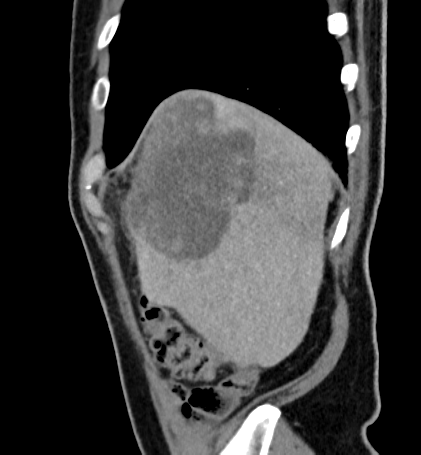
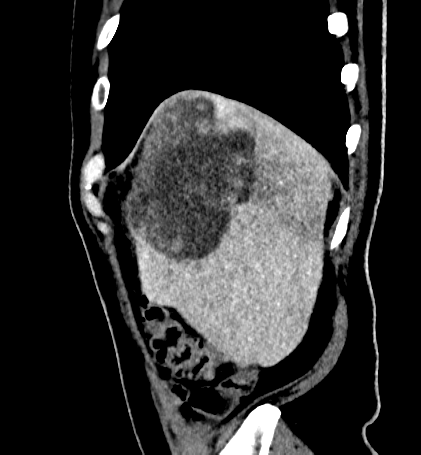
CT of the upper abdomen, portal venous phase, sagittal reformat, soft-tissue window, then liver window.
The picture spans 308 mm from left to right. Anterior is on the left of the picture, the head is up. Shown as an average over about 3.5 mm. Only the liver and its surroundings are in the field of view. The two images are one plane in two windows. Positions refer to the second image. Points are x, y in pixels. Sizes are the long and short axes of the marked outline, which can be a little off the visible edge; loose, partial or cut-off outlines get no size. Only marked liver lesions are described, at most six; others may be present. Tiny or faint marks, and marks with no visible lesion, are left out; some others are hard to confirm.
- Findings: There is a large lobulated hypoattenuating, poorly enhancing mass lesion in the right hepatic lobe, abutting the liver capsule.
- Appearance: It is hypoattenuating to the liver parenchyma by about 50 HU (40 versus 90 HU). It may consist of adjoining lesions.
- Position: It lies at (195, 173).
- Impression: Large lobulated hypoattenuating, poorly enhancing mass lesion in the right hepatic lobe.